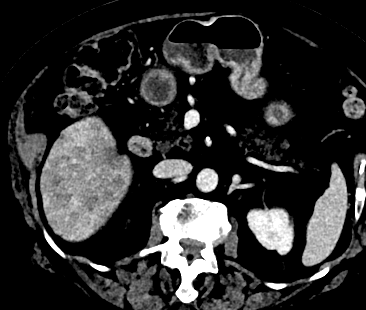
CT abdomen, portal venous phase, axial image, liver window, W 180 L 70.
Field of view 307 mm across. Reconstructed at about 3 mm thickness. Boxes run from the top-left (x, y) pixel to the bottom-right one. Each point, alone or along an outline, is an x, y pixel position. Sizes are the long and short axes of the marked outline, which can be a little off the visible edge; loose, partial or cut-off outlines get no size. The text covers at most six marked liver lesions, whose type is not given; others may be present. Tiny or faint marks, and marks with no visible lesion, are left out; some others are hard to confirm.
Findings: This slice shows at least four marked liver lesions. (1) Mildly hypoattenuating lesion mainly in the right lobe, subcapsular, at (102, 148). (2) Mildly hypoattenuating lesion, in the right lobe, at (53, 181). (3) Round hypoattenuating lesion, 1.1 x 1.0 cm, in the right liver lobe, outline 89,196 94,196 97,198 96,203 92,207 89,207 86,204 86,199. (4) Slightly hypoattenuating focal lesion, in the right lobe, at (108, 195). Lesion 1 is hypoattenuating to the liver parenchyma by about 15 HU (70 versus 85 HU).
IMPRESSION: Multiple liver lesions in the right lobe. All are hypoattenuating to the liver.